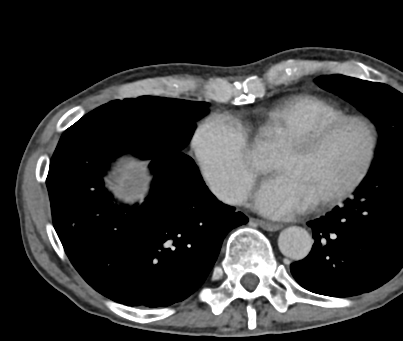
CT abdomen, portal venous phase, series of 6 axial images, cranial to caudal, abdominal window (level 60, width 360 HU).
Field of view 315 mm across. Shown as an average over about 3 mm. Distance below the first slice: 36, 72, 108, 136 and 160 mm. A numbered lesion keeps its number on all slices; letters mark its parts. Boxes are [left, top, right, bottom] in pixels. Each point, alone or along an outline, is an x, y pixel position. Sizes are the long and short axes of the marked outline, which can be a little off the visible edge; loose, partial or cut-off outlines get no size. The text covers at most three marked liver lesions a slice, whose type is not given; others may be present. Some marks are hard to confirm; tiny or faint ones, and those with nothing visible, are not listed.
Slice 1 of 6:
(1) This slice shows an ovoid faintly hypoattenuating lesion in the right lobe. It is larger on the slices below. It measures about 50 HU against about 65 HU in the liver around it. Location on the image: (134, 184).
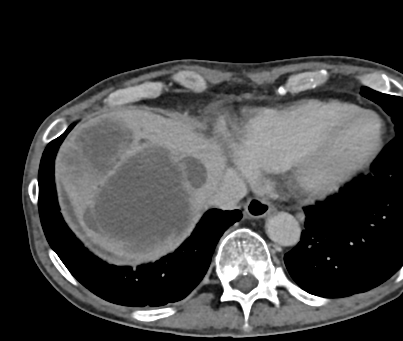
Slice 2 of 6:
(1) Lobulated hypoattenuating lesion mainly in the right lobe, about 116 by 90 mm overall. It measures about 30 HU against about 85 HU in the liver around it. It may consist of adjoining lesions. Location on the image: [60, 118, 206, 252].
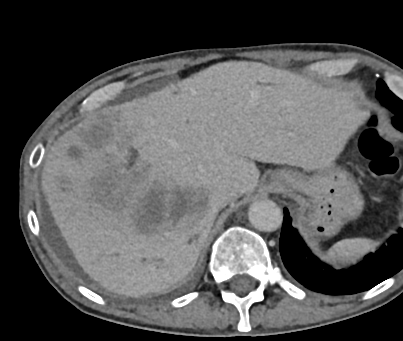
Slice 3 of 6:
(1) There is a poorly enhancing, hypoattenuating mass lesion mainly in the right lobe, measuring about 118 by 46 mm overall. It measures about 55 HU against about 85 HU in the liver around it. Its outline is notched, as when neighboring lesions touch. Position: [68, 110, 208, 232].
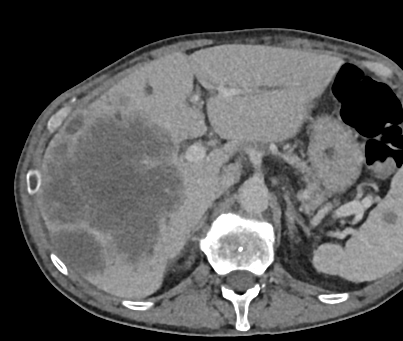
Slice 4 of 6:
At least two marked liver lesions are seen on this slice. (1) Hypoattenuating, poorly enhancing lesion, 135 by 110 mm, mostly in the right hepatic lobe, within [36, 112, 183, 275]. (2) Hypoattenuating lesion, 8 mm, in the liver, within [144, 85, 152, 94]. Lesion 1 measures about 35 HU against about 90 HU in the liver around it.
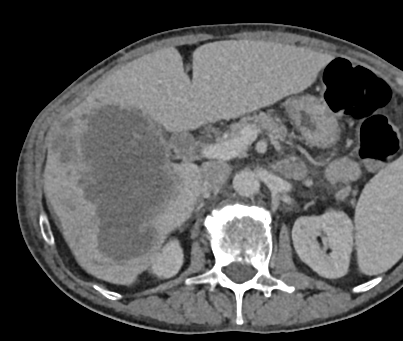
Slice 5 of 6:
This slice shows two marked areas that join into one lesion outside it. (1a) Lobulated hypoattenuating, poorly enhancing part mostly in the right hepatic lobe, 128 by 77 mm overall, within [51, 104, 179, 264]. (1b) Hypoattenuating part, in the right liver lobe, at (70, 206). Part 1a's attenuation is about 35 HU; the adjacent liver is about 85 HU. It may consist of adjoining lesions.
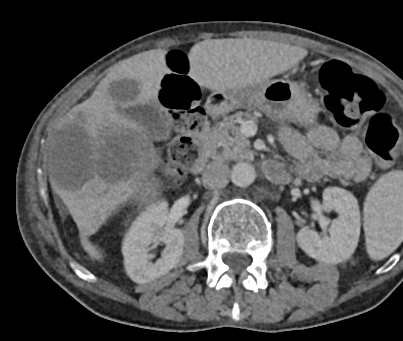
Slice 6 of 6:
Two focal liver lesions are marked on this slice. (1) Lobulated hypoattenuating, poorly enhancing lesion in the right lobe, 98 by 60 mm overall, within [42, 111, 158, 199]. (3) Poorly enhancing, hypoattenuating focal lesion, 26 by 20 mm, mostly in the right hepatic lobe, within [108, 78, 139, 103]. Lesion 1 measures about 35 HU against about 80 HU in the liver around it. Its outline is notched, as when neighboring lesions touch.
Summary: Three marked liver lesions are seen on these slices.